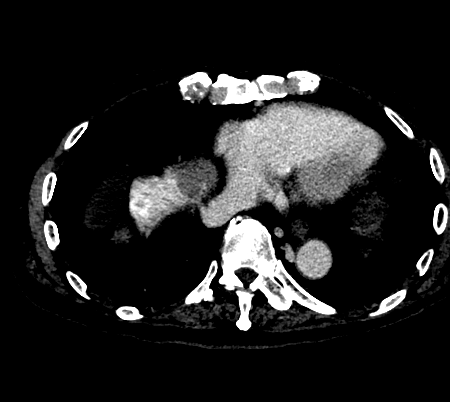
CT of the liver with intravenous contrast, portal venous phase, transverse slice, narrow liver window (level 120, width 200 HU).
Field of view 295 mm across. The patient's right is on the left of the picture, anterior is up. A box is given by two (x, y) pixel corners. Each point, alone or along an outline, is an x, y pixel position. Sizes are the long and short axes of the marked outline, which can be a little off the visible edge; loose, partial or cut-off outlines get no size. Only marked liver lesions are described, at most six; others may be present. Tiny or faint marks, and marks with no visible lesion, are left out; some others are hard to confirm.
Description: This slice shows a large lesion mainly in the right lobe. Position: (151, 201).
Impression: Large lesion mainly in the right lobe.